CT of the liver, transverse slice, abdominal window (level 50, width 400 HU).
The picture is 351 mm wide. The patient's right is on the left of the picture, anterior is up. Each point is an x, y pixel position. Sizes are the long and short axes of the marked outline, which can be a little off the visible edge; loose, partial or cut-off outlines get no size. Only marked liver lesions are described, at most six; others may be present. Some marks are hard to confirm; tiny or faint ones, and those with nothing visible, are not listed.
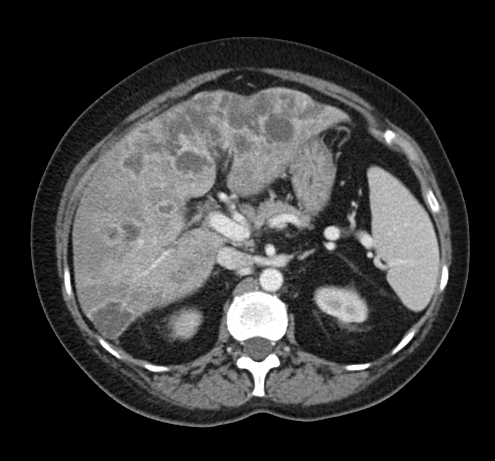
Findings: There are at least seven marked areas on this slice; they are parts of at least four liver lesions. (1) Large hypoattenuating lesion, mostly in the left hepatic lobe, subcapsular, at (188, 135). (2a) Hypoattenuating part in the right hepatic lobe, toward the back, abutting the liver capsule, at (111, 319). (2b) Part in the right hepatic lobe, at (126, 227). (2c) Lobulated hypoattenuating part in the right hepatic lobe, at (91, 260). (3) Hypoattenuating lesion mainly in the right lobe, at (201, 255). (4) Hypoattenuating focal lesion, 1.5 x 1.2 cm, in the left liver lobe, at (242, 144). Lesion 1 is hypoattenuating to the liver parenchyma by about 40 HU (55 versus 95 HU). Its attenuation is heterogeneous, from about 20 to 110 HU. Its outline is notched, as when neighboring lesions touch.
Conclusion: Multiple liver lesions in both lobes.